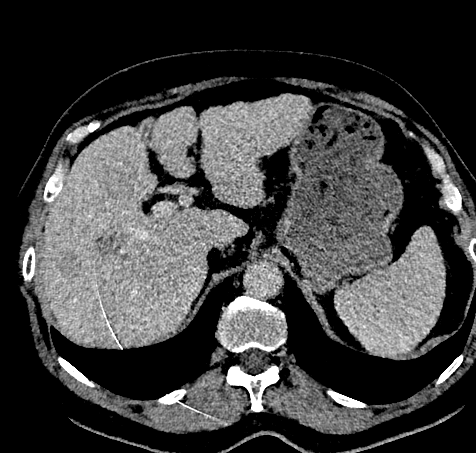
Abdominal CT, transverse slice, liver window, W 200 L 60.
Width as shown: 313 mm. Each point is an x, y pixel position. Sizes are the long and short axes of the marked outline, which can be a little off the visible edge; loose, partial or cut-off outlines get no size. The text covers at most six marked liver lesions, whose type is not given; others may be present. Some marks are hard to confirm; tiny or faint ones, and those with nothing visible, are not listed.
- Findings: A round hypoattenuating focal lesion is seen in the right liver lobe; it measures about 20 x 17 mm on this slice.
- Appearance: It is hypoattenuating to the liver parenchyma by about 25 HU (60 versus 85 HU).
- Impression: Round hypoattenuating focal lesion in the right liver lobe, 2.0 cm on this slice.